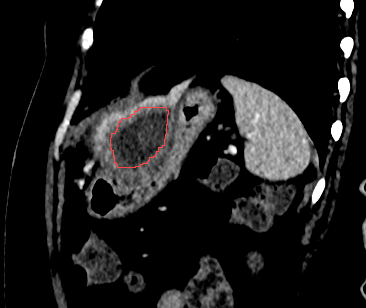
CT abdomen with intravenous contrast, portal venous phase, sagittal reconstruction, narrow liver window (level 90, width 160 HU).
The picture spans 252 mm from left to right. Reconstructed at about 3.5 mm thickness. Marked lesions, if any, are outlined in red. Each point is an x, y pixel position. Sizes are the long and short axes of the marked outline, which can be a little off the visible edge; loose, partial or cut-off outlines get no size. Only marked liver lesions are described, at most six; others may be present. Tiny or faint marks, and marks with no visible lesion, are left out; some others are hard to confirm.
Findings: A hypoattenuating, poorly enhancing lesion is seen in the left lobe; it measures about 5.1 x 3.2 cm on this plane. It measures about 45 HU against about 95 HU in the liver around it.
IMPRESSION: Hypoattenuating, poorly enhancing lesion in the left lobe, up to 5.1 cm here.